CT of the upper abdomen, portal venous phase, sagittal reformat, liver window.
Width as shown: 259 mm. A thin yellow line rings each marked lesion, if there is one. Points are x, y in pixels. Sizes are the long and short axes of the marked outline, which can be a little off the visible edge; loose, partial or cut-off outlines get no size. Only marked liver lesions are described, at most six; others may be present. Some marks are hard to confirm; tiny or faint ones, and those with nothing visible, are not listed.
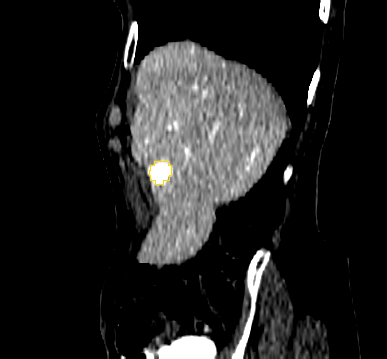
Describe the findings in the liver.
A hyperattenuating lesion is seen in the right lobe; it measures about 1.6 x 1.4 cm on this plane.